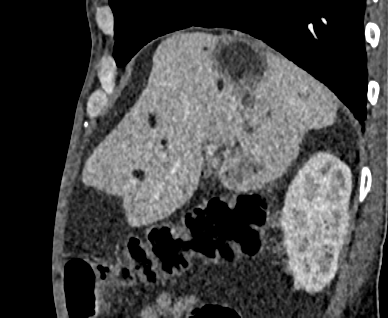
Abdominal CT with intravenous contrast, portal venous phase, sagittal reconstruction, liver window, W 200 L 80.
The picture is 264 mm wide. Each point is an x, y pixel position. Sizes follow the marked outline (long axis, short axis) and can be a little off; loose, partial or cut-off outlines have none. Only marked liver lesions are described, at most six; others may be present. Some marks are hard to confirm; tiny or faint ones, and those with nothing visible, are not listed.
{"findings": "There are at least three marked areas on this plane; they are parts of at least two liver lesions. (1) Hypoattenuating lesion, 50 by 34 mm, in the right hepatic lobe, at (237, 61). (2a) Hypoattenuating part, in the right hepatic lobe, at (234, 173). Only its margin lies in this plane. (2b) Hypoattenuating part in the right lobe, at (233, 150). This plane passes near its edge.", "appearance": "Lesion 1 measures about 35 HU against about 95 HU in the liver around it. It enhances only in part, measuring from about 20 to 70 HU.", "impression": "Multiple liver lesions in the right lobe. All are hypoattenuating to the liver."}